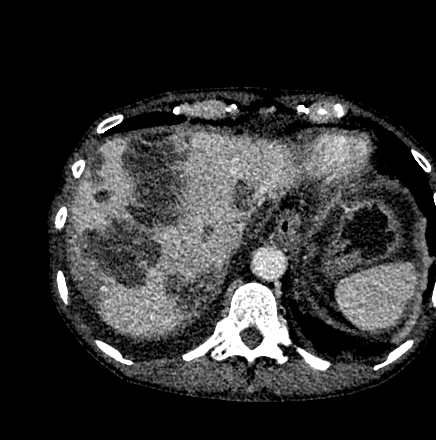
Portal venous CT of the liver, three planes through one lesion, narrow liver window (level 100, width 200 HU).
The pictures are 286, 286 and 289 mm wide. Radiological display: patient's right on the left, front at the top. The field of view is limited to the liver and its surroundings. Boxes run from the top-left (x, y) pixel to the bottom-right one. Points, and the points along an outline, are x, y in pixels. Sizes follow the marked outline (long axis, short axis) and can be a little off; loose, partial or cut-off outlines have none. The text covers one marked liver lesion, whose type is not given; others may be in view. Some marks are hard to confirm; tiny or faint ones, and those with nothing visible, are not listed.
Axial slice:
This slice shows a hypoattenuating lesion in the liver, about 21 x 17 mm. It measures about 65 HU against about 120 HU in the liver around it. Location on the image: (230, 180) to (255, 211).
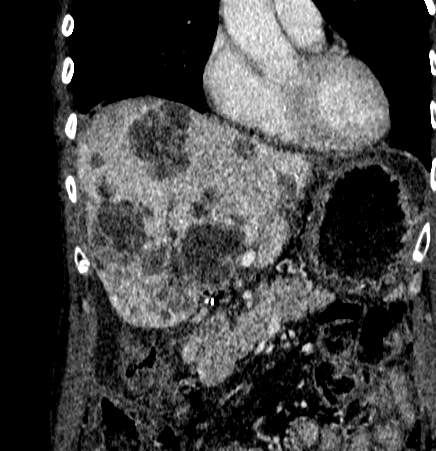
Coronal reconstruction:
15 x 15 mm. It lies within (233, 137) to (255, 159).
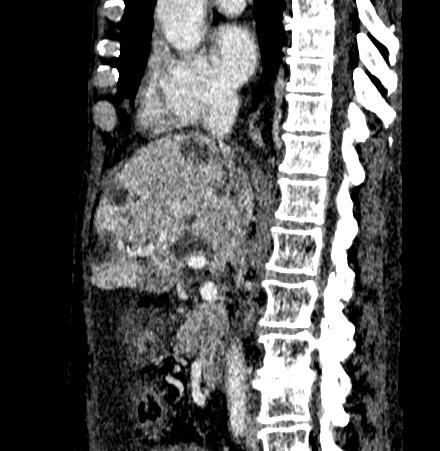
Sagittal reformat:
22 x 15 mm. It lies within (180, 137) to (211, 164).
Impression: The lesion is 1.8 x 2.1 x 1.8 cm in extent (transverse x anteroposterior x craniocaudal), about 3 mL.